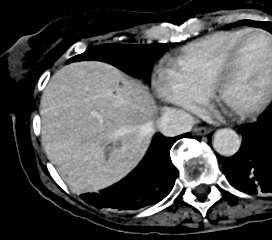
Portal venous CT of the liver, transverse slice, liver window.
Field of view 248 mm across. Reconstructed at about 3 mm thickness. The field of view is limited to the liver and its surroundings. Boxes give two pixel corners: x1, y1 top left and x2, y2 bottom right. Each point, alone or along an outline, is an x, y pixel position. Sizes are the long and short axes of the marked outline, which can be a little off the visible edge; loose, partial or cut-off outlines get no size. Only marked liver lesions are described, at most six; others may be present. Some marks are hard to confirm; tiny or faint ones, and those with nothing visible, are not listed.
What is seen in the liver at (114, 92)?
Hypoattenuating lesion in the right hepatic lobe, about 0.3 cm. At this size it is too small to characterize.
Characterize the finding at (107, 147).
Hypoattenuating lesion in the right lobe, about 2.0 x 1.2 cm. Its attenuation is about 85 HU; the adjacent liver is about 115 HU.
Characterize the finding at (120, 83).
Hypoattenuating lesion in the right hepatic lobe, toward the front, about 0.5 cm. At this size it is too small to characterize.